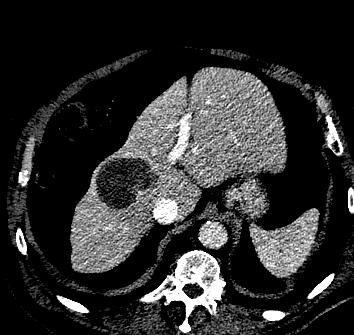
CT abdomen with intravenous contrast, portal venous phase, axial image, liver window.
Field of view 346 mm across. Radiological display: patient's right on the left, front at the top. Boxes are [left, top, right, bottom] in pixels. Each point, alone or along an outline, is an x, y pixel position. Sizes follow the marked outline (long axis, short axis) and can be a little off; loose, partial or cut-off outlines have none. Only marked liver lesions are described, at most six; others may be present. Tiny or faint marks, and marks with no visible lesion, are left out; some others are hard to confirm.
Findings: A hypoattenuating mass is seen in the liver; it measures about 61 x 49 mm on this slice. Its attenuation is about 35 HU; the adjacent liver is about 95 HU. It is well circumscribed. Outline: 113,159 141,159 149,165 150,169 157,176 157,179 154,186 148,188 144,191 140,191 136,195 134,202 125,208 115,208 106,204 100,198 97,191 97,185 95,180 96,174 100,167 105,162.
IMPRESSION: Hypoattenuating mass, 6.1 cm, in the liver.